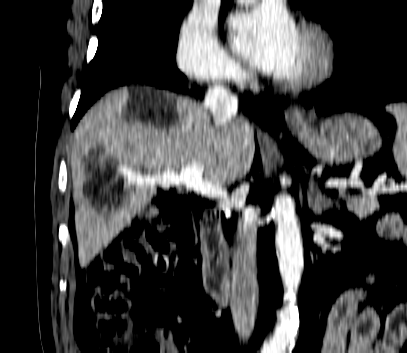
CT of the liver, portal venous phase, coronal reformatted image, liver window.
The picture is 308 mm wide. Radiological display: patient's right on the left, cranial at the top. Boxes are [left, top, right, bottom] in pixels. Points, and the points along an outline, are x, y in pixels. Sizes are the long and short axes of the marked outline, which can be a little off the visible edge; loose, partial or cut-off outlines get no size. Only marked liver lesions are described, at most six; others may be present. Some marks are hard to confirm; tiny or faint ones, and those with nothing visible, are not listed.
One marked liver lesion appears as two separate parts on this plane. (1a) Lobulated poorly enhancing, hypoattenuating part in the right lobe, 51 by 36 mm overall, outline 93,148 100,148 101,154 97,158 98,162 105,162 106,158 115,158 119,174 131,188 122,207 115,207 108,213 97,213 96,210 88,207 83,194 86,177 84,162. (1b) 45 by 33 mm poorly enhancing, hypoattenuating part in the right liver lobe, subcapsular, outline 130,86 154,86 155,89 160,89 161,92 169,92 169,95 174,99 177,115 173,128 170,128 169,131 160,131 159,128 153,128 152,124 139,124 138,121 133,121 132,118 126,118 125,112 126,106 128,105. Part 1a measures about 35 HU against about 90 HU in the liver around it. Its outline is notched, as when neighboring lesions touch.